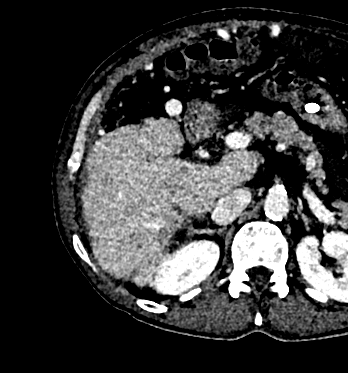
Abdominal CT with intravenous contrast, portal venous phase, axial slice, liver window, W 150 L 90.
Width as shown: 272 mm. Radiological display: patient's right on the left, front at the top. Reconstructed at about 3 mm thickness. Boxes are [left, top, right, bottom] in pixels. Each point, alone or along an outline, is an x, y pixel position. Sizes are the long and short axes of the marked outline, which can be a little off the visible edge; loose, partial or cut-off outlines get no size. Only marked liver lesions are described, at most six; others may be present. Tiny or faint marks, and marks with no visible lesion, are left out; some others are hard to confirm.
On this image: No marked lesion here. The liver measures about 110 HU.